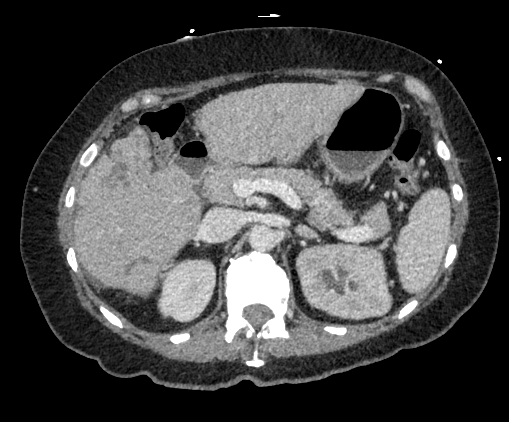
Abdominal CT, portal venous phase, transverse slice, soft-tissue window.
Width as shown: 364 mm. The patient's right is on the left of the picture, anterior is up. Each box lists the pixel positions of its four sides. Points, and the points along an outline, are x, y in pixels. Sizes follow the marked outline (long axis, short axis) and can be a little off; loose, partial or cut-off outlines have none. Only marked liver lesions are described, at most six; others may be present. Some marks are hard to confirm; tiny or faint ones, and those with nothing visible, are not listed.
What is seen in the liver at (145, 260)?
Hypoattenuating lesion in the right hepatic lobe. It is larger on the slices above.
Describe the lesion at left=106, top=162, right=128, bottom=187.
Poorly enhancing, hypoattenuating lesion in the right lobe, about 20 x 13 mm. It measures about 55 HU against about 90 HU in the liver around it.